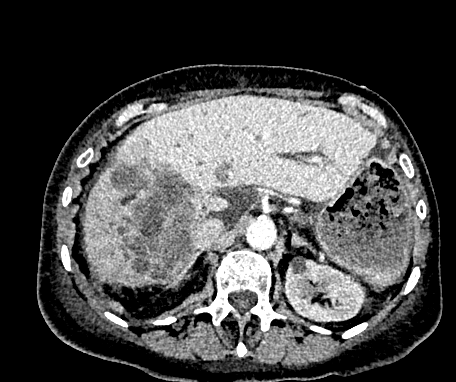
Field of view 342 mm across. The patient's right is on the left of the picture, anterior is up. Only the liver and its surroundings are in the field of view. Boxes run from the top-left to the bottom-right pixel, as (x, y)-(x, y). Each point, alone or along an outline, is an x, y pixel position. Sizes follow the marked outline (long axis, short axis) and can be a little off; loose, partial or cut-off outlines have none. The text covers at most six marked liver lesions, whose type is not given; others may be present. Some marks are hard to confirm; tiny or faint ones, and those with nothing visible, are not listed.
CT of the upper abdomen, transverse slice, narrow liver window (level 40, width 150 HU).
Two focal liver lesions are marked on this slice. (1) Hypoattenuating lesion, 96 by 61 mm, mostly in the right hepatic lobe, within (110, 157)-(196, 281). (2) Hypoattenuating focal lesion, in the left liver lobe, at (222, 176). Lesion 1 measures about 40 HU against about 70 HU in the liver around it.